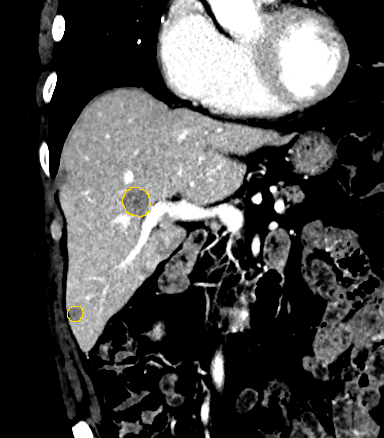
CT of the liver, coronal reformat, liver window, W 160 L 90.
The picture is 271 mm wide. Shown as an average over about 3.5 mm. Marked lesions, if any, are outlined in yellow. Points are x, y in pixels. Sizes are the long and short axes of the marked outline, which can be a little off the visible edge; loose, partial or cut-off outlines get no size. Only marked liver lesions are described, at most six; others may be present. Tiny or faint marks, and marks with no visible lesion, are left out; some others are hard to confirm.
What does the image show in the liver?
Two marked liver lesions are seen on this plane. (1) Rounded hypoattenuating focal lesion, 21 x 18 mm, in the right liver lobe, at (136, 202). (2) 11 x 10 mm round hypoattenuating focal lesion in the right liver lobe, at (75, 313).
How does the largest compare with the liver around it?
Lesion 1 is hypoattenuating to the liver parenchyma by about 35 HU (85 versus 120 HU).